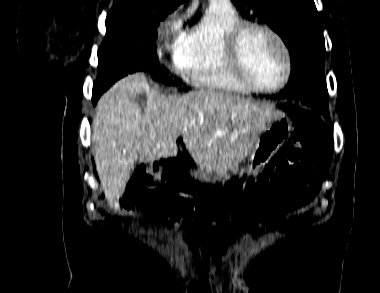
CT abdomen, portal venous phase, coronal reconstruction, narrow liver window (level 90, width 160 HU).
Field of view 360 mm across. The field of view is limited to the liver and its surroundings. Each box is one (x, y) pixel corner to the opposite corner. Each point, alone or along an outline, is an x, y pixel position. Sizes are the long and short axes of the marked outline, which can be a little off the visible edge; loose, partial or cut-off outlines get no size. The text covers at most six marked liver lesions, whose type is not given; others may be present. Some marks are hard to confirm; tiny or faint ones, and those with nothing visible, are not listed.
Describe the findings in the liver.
Hypoattenuating focal lesion in the liver, about 16 by 12 mm.
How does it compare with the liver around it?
Its attenuation is about 70 HU; the adjacent liver is about 115 HU.
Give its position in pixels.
Position: (134, 93) to (146, 107).